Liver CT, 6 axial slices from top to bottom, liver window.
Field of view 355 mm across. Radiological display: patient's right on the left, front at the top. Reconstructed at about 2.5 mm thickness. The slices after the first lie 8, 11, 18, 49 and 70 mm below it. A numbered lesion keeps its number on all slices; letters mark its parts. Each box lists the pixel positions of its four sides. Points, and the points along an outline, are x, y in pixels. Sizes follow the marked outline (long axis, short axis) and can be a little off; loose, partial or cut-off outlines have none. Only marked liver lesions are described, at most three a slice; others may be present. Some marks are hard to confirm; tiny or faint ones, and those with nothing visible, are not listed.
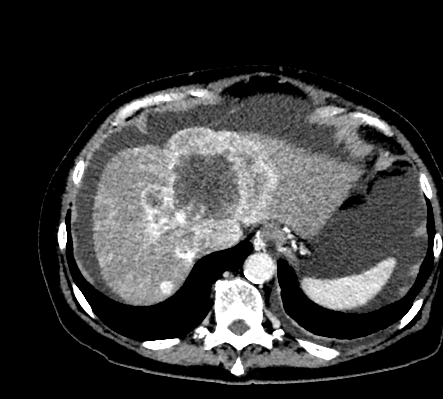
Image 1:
This slice shows two marked liver lesions. (1) Large heterogeneous lesion, in the liver, at (215, 179). (2) Rounded hyperattenuating focal lesion, 1.0 x 0.9 cm, in the right hepatic lobe, toward the back, within left=160, top=282, right=171, bottom=292. Lesion 1 is heterogeneous, ranging from about 15 to 110 HU. Its outline is notched, as when neighboring lesions touch.
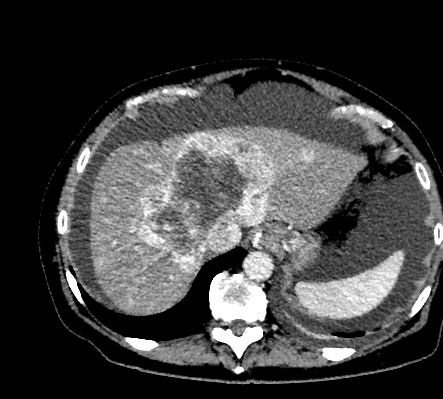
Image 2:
Two focal liver lesions are marked on this slice. (1) Large heterogeneous lesion, in the liver, at (215, 177). (3) 1.1 x 1.0 cm hyperattenuating lesion in the left lobe, within left=301, top=149, right=313, bottom=161. Lesion 1's attenuation is heterogeneous, from about 10 to 115 HU.
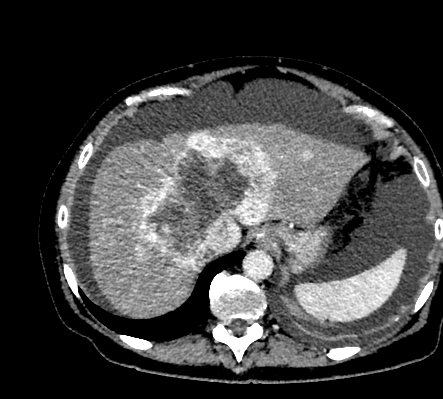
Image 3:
Two marked liver lesions are seen on this slice. (1) Large heterogeneous mass lesion in the liver, at (218, 176). (3) Hyperattenuating lesion, 0.9 cm, in the left lobe, within left=302, top=150, right=312, bottom=160. Lesion 1 is heterogeneous, ranging from about 10 to 125 HU.
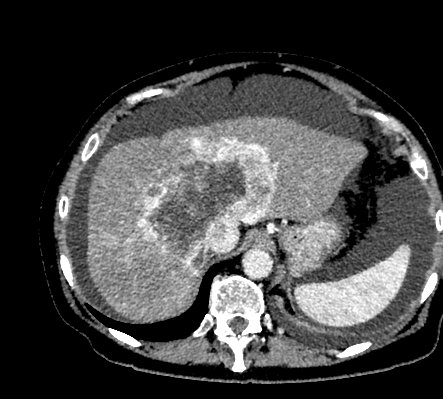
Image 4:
Two marked liver lesions are seen on this slice. (1) Large lobulated heterogeneous lesion, in the liver, at (182, 216). (4) Round hypoattenuating lesion, 1.2 x 1.2 cm, in the liver, within left=193, top=254, right=207, bottom=268. Lesion 1 is heterogeneous, ranging from about 15 to 115 HU. It may consist of adjoining lesions.
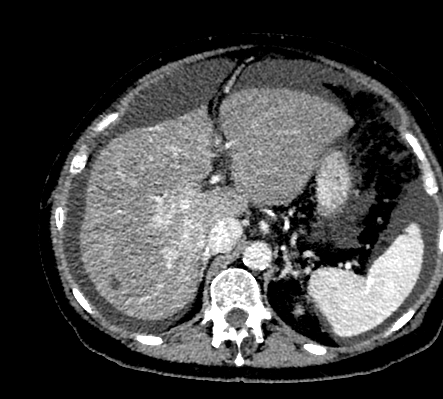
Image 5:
(5) This slice shows a rounded hypoattenuating focal lesion in the right lobe, posteriorly, about 1.0 x 0.8 cm. It measures about 20 HU against about 65 HU in the liver around it. Its bounding box is left=110, top=278, right=119, bottom=289.
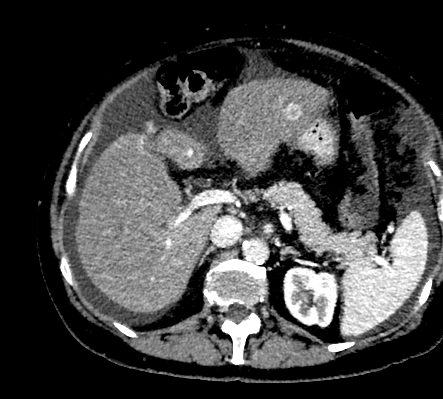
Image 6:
(6) There is a rounded hyperattenuating focal lesion in the left lobe, measuring about 1.5 x 1.4 cm. It is hyperattenuating to the liver parenchyma by about 40 HU (100 versus 60 HU). Position: left=284, top=103, right=301, bottom=120.
Summary: Six marked liver lesions are seen on these slices in both lobes.